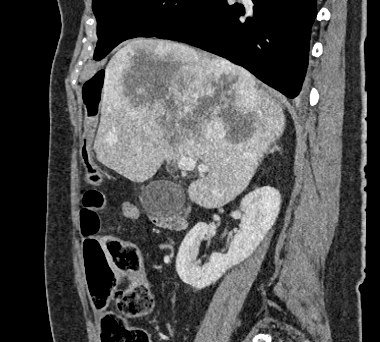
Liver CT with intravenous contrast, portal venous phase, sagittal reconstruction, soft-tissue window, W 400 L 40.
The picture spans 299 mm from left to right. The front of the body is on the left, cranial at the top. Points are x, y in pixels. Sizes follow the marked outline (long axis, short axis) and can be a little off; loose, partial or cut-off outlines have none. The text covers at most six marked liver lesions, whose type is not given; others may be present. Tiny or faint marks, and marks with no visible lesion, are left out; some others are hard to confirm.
On this image: There is a large lobulated heterogeneously enhancing mass lesion in the liver, subcapsular. It is partially enhancing, ranging from about 20 to 140 HU. Its outline is notched, as when neighboring lesions touch. It lies at (154, 77).
Conclusion: Large lobulated heterogeneously enhancing mass lesion in the liver on this plane.